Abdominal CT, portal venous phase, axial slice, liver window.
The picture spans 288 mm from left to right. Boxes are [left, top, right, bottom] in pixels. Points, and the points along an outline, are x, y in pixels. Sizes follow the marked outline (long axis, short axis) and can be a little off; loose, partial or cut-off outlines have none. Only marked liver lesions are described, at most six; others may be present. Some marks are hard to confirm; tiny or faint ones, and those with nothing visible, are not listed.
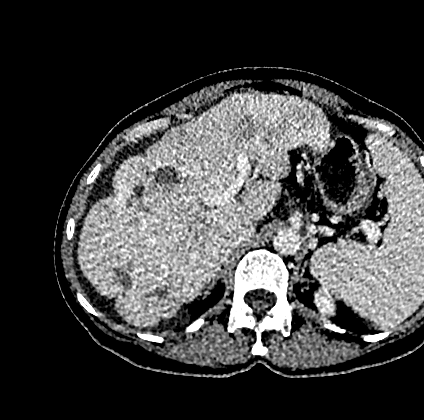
- Findings: This slice shows at least four marked liver lesions. (1) Hypoattenuating lesion mainly in the right lobe, at (163, 179). (2) Hypoattenuating lesion in the left lobe, at (248, 130). (3) Ovoid hypoattenuating, poorly enhancing focal lesion, 1.7 x 1.2 cm, in the right liver lobe, outline 116,268 126,270 131,277 132,284 129,288 125,288 113,280 112,272. (4) Ovoid hypoattenuating focal lesion, 1.0 x 0.7 cm, in the right hepatic lobe, outline 161,288 167,289 167,295 162,298 156,297 155,292.
- Appearance: Lesion 1's attenuation is about 60 HU; the adjacent liver is about 100 HU. It is partially enhancing, ranging from about 20 to 100 HU. Its outline is notched, as when neighboring lesions touch.
- Impression: Multiple liver lesions in both lobes. All are hypoattenuating to the liver.